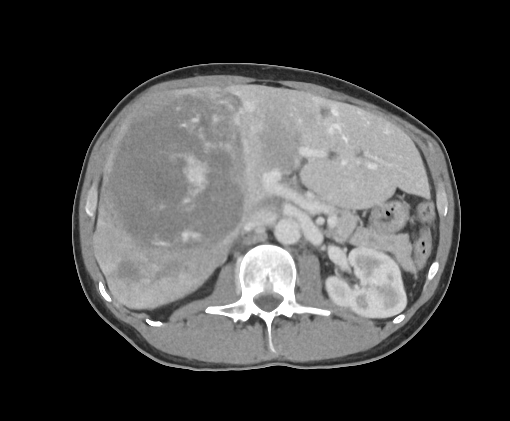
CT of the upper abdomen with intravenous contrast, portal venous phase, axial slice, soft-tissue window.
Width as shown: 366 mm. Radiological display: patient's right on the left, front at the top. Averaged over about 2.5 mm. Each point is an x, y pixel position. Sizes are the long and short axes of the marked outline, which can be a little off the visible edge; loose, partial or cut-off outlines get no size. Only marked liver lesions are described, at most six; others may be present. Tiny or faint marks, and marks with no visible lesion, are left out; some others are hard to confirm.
Findings: This slice shows five marked areas, which belong to three liver lesions. (1) Oval hypoattenuating mass, 131 by 100 mm, in the liver, at (157, 195). (2a) 47 by 35 mm ovoid hypoattenuating part mainly in the left lobe, at (278, 141). (3) Poorly enhancing, hypoattenuating lesion, 19 by 18 mm, in the right lobe, at (128, 270). (2b) Part in the left hepatic lobe, at (308, 118). (2c) Hypoattenuating part in the left lobe, at (323, 111). Lesion 1's attenuation is about 55 HU; the adjacent liver is about 90 HU. It shows heterogeneous contrast enhancement, from about 40 to 100 HU.
Conclusion: Multiple liver lesions in both lobes, up to 13.1 cm here.